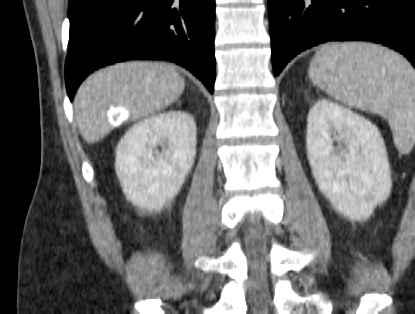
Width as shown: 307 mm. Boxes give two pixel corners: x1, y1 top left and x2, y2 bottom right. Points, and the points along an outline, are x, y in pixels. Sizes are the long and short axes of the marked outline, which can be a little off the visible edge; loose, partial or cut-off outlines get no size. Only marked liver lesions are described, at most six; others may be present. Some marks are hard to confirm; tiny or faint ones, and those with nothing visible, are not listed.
CT of the liver, portal venous phase, coronal reconstruction, abdominal window (level 40, width 400 HU).
A markedly hyperattenuating lesion is seen in the right lobe, subcapsular; it measures about 16 x 15 mm on this plane. It contains markedly hyperattenuating material (over 300 HU) at (124, 115). Its bounding box is x1=108 y1=105 x2=127 y2=126.